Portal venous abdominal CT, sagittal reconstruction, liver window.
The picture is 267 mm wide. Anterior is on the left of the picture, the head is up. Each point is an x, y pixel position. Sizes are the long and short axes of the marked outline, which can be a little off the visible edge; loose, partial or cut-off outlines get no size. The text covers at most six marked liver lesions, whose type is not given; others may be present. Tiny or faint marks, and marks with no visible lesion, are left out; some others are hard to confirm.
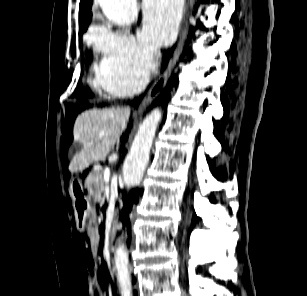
- Findings: A hypoattenuating, poorly enhancing focal lesion is seen in the left lobe, subcapsular; it measures about 14 by 9 mm on this plane.
- Appearance: Its attenuation is about 60 HU; the adjacent liver is about 120 HU. It is well circumscribed.
- Position: (77, 146).
- Impression: Hypoattenuating, poorly enhancing focal lesion, 1.4 cm, in the left lobe.